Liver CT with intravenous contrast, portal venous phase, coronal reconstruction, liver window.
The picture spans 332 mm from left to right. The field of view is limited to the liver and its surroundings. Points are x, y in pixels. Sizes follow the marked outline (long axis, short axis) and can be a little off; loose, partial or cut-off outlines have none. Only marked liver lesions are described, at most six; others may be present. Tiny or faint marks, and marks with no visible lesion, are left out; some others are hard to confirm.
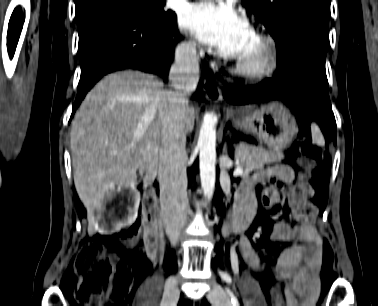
Hypoattenuating mass in the right liver lobe, subcapsular, about 5.0 x 3.3 cm. It is hypoattenuating to the liver parenchyma by about 50 HU (60 versus 110 HU). It is partially enhancing, ranging from about 30 to 105 HU.